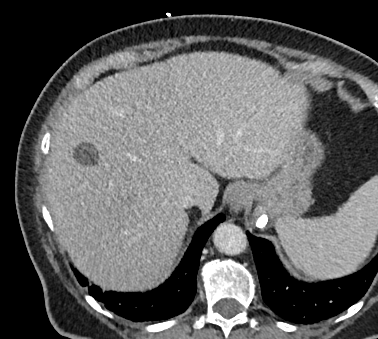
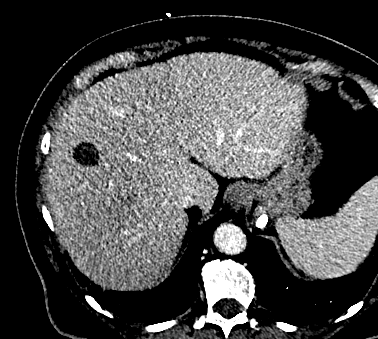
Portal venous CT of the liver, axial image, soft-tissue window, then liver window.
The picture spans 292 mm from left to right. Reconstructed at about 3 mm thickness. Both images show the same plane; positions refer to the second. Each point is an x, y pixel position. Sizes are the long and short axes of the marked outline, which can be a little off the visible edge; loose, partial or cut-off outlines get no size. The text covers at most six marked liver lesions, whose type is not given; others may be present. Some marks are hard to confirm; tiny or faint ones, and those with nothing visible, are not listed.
A rounded hypoattenuating lesion is seen in the right hepatic lobe; it measures about 20 by 18 mm on this slice. Its attenuation is about 5 HU; the adjacent liver is about 90 HU.